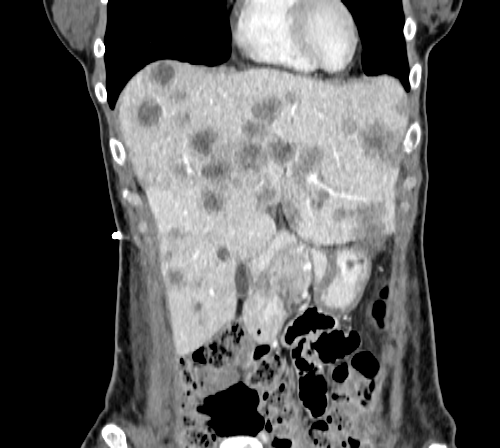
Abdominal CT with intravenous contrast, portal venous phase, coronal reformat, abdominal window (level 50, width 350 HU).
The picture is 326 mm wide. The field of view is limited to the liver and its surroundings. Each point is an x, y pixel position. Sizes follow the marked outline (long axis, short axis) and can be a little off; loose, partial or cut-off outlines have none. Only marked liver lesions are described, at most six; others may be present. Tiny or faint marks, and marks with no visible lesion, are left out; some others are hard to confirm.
There are 11 marked areas on this plane; they are parts of nine liver lesions. (1a) Large hypoattenuating part, in the liver, at (280, 171). (2) Lobulated hypoattenuating lesion, mainly in the right lobe, subcapsular, at (161, 98). (3a) Lobulated hypoattenuating part in the left lobe, 44 by 25 mm overall, at (376, 141). (3b) Hypoattenuating part, 34 by 24 mm overall, in the left lobe, at (364, 214). (4) 12 by 11 mm round hypoattenuating focal lesion in the right liver lobe, at (175, 278). (5) Ovoid hypoattenuating focal lesion, 14 by 8 mm, in the left liver lobe, at (317, 202).